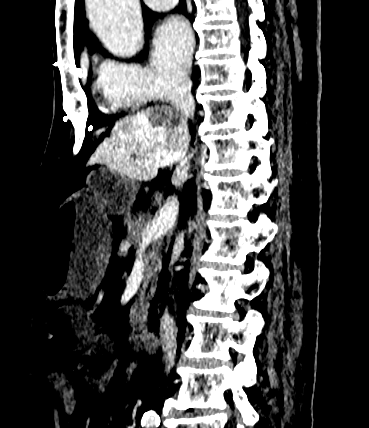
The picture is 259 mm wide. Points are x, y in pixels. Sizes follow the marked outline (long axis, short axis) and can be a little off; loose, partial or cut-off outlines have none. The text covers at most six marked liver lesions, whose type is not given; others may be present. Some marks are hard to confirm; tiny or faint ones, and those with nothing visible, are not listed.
CT of the liver, portal venous phase, sagittal reformatted image, liver window.
- Findings: A hypoattenuating mass lesion is seen in the liver.
- Appearance: Its attenuation is about 75 HU; the adjacent liver is about 120 HU. It shows heterogeneous contrast enhancement, from about 45 to 145 HU.
- Position: (164, 117).
- Impression: Hypoattenuating mass lesion in the liver.